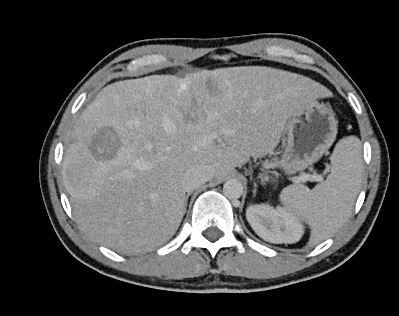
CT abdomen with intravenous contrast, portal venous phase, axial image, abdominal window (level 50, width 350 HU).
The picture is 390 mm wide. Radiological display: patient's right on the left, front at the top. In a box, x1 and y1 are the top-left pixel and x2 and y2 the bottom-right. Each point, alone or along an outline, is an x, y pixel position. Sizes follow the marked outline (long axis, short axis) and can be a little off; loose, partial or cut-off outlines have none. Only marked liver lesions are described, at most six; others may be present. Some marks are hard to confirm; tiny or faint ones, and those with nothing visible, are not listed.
- Findings: Two focal liver lesions are marked on this slice. (1) Large heterogeneously enhancing mass lesion, in the right liver lobe, at (99, 145). (2) Large heterogeneously enhancing lesion in the left liver lobe, at (205, 93).
- Impression: Two liver lesions in both lobes on this slice.